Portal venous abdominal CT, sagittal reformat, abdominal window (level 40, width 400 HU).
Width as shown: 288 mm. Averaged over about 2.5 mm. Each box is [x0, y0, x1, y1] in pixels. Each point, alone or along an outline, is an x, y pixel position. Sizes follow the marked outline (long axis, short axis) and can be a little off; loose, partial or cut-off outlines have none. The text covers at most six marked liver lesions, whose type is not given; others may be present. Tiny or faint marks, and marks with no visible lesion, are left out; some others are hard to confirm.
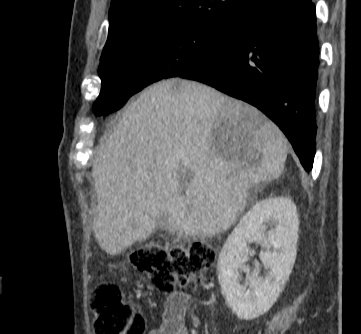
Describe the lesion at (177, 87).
Round hypoattenuating, poorly enhancing lesion in the right hepatic lobe, subcapsular, about 1.1 x 1.0 cm. It measures about 45 HU against about 85 HU in the liver around it.
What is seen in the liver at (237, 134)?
Round poorly enhancing, hypoattenuating mass lesion in the right liver lobe, posteriorly, abutting the liver capsule, about 5.8 x 4.9 cm. It is hypoattenuating to the liver parenchyma by about 35 HU (45 versus 80 HU).